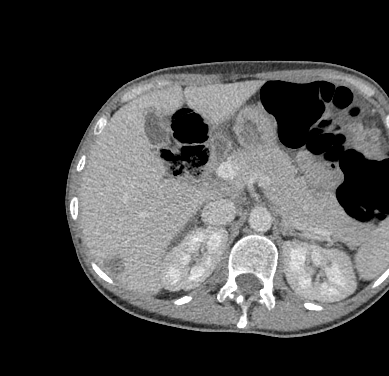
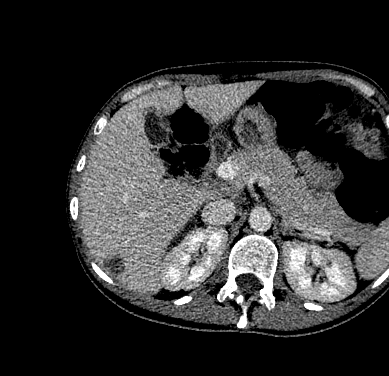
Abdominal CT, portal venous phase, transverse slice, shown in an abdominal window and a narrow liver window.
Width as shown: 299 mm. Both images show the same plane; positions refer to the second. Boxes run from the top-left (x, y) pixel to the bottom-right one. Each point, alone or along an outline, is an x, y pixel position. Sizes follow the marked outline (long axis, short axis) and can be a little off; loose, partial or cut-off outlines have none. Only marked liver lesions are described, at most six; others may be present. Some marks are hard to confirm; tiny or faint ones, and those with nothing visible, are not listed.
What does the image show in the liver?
There is a rounded poorly enhancing, hypoattenuating lesion in the right liver lobe, toward the back, measuring about 1.7 x 1.5 cm.
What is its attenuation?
It is hypoattenuating to the liver parenchyma by about 55 HU (45 versus 100 HU).
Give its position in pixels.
Position: (103, 256) to (124, 275).